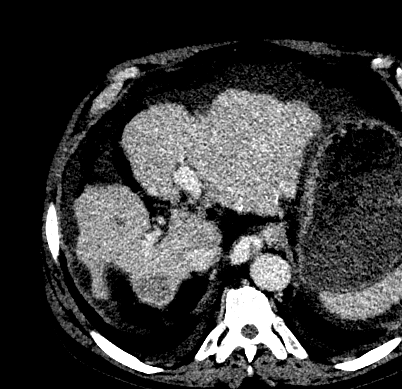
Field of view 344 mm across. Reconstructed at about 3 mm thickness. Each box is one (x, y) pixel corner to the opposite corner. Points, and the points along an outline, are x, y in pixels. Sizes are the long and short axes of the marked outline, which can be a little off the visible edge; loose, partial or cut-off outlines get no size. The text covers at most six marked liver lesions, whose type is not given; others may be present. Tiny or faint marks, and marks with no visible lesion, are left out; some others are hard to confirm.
CT abdomen with intravenous contrast, portal venous phase, axial image, liver window, W 160 L 80.
On this image: This slice shows at least two marked liver lesions. (1) 30 x 20 mm hypoattenuating lesion in the liver, outline 157,273 166,275 169,278 170,292 168,294 163,296 150,295 141,292 137,288 137,281 140,278. (2) Hypoattenuating lesion, in the liver, at (119, 221). It is larger on the slices above. Lesion 1 is hypoattenuating to the liver parenchyma by about 25 HU (75 versus 100 HU).
Conclusion: Multiple liver lesions, up to 3.0 cm here.